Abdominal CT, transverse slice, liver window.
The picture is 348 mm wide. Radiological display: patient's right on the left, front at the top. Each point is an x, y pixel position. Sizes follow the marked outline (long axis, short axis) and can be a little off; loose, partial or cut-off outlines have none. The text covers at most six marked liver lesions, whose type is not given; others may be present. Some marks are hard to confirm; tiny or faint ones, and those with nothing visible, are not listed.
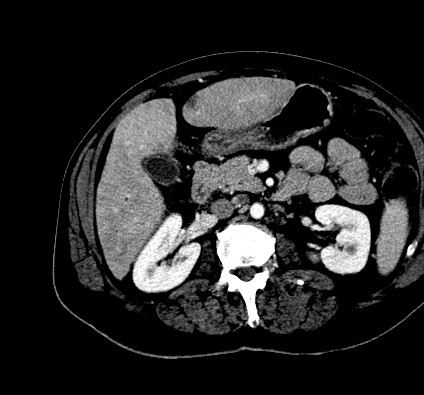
{"findings": "Hypoattenuating focal lesion in the liver, abutting the liver capsule, about 9 mm.", "position": "(191, 103).", "impression": "Hypoattenuating focal lesion in the liver, up to 9 mm here."}